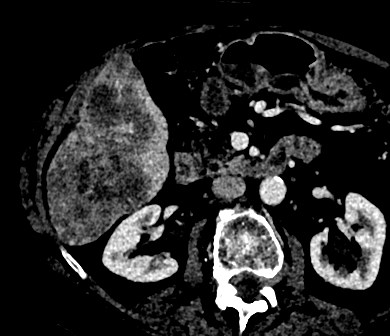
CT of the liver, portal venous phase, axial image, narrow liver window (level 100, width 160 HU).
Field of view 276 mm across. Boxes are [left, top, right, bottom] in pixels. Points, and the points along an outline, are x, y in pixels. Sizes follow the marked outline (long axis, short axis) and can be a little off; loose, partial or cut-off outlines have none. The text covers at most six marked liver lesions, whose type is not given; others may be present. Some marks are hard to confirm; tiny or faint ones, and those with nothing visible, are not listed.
Description: Lobulated lesion mostly in the right hepatic lobe, abutting the liver capsule, about 136 x 72 mm overall. It enhances only in part, measuring from about 35 to 90 HU. Its outline is notched, as when neighboring lesions touch. It lies within [47, 56, 155, 241].
Summary: Lobulated lesion mostly in the right hepatic lobe, 13.6 cm on this slice.